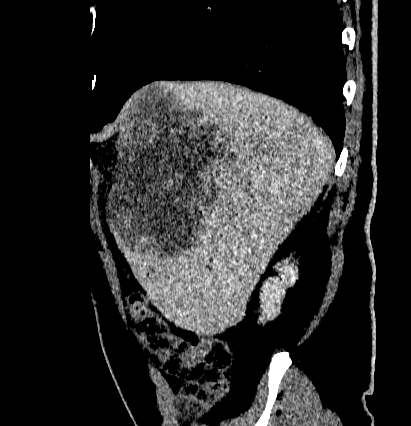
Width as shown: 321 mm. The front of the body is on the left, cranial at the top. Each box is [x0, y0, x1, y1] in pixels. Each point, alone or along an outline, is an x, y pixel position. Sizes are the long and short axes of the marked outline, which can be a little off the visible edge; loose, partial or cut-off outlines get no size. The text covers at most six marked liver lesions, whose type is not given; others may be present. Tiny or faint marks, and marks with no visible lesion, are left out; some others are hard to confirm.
CT of the liver, sagittal reformatted image, liver window.
FINDINGS: There is a large hypoattenuating lesion in the right lobe, subcapsular. Its attenuation is about 40 HU; the adjacent liver is about 80 HU. It lies at (160, 207).
Summary: Large hypoattenuating lesion in the right lobe on this plane.